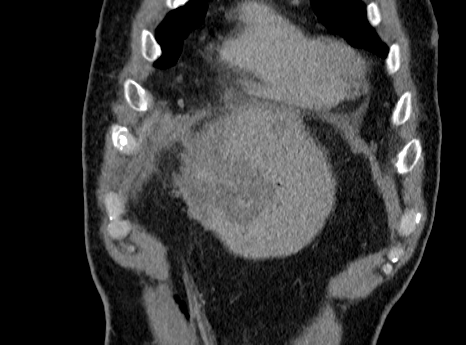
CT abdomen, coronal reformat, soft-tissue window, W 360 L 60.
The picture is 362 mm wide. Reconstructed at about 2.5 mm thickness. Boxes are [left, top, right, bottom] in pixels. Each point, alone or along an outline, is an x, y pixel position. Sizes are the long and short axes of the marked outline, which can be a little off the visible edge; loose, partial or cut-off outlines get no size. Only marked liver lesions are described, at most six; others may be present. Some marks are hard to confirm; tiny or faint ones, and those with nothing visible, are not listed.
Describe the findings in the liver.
A lobulated hypoattenuating mass lesion is seen mostly in the left hepatic lobe; it measures about 83 by 63 mm overall on this plane.
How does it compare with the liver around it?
It is hypoattenuating to the liver parenchyma by about 20 HU (50 versus 70 HU). It could be a cluster of lesions or two adjacent lesions that have merged.
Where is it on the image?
Its bounding box is [187, 123, 276, 224].